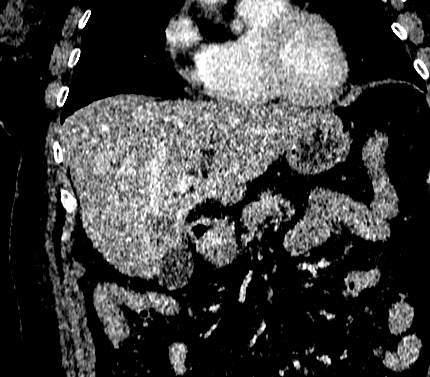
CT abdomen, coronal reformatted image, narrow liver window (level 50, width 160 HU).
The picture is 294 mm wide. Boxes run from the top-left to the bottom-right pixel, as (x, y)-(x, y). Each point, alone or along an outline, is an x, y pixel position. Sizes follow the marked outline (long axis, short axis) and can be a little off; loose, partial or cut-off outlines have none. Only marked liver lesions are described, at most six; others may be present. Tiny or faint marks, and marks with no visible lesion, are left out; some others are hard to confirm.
{"findings": "Two focal liver lesions are marked on this plane. (1) 2.0 x 1.7 cm hypoattenuating lesion in the liver, within (146, 217)-(170, 245). (2) Hypoattenuating lesion, 0.7 cm, in the right lobe, within (111, 159)-(120, 167). Lesion 2 is too small to characterize.", "appearance": "Lesion 1 is hypoattenuating to the liver parenchyma by about 30 HU (40 versus 70 HU).", "impression": "Two liver lesions, the largest 2.0 cm on this plane."}